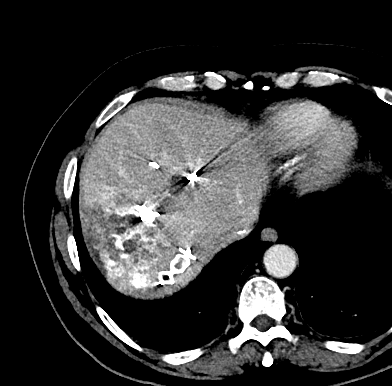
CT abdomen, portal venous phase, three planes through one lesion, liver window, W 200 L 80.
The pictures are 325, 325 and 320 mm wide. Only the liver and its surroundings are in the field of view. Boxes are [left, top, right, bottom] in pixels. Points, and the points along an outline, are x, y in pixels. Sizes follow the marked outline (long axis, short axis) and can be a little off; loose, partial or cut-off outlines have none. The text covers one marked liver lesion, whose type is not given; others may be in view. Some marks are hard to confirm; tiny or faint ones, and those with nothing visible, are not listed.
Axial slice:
There is a hypoattenuating focal lesion in the liver. It is hypoattenuating to the liver parenchyma by about 70 HU (25 versus 95 HU). Its margin is well defined. Position: (177, 187).
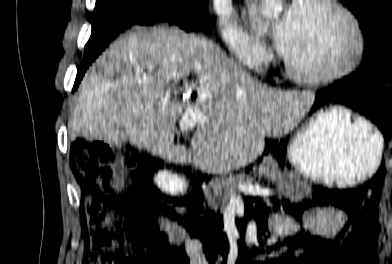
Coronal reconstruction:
Position: (178, 85).
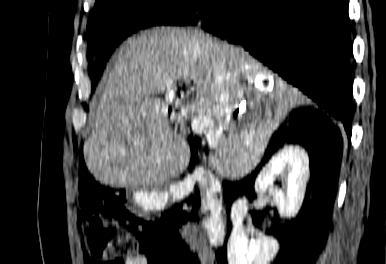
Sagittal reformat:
Location on the image: (182, 85).
Conclusion: Hypoattenuating focal lesion in the liver.